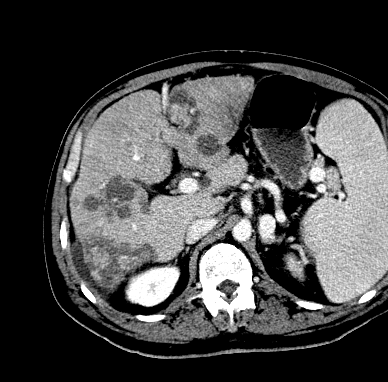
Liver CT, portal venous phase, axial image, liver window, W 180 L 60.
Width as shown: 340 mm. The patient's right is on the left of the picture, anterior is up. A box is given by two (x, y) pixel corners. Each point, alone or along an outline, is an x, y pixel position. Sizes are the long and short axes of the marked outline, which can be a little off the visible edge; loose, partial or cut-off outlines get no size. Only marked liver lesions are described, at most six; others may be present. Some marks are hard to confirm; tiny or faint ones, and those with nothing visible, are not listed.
- Findings: There are at least five marked areas on this slice; they are parts of at least two liver lesions. (1a) Large hypoattenuating part, in the right liver lobe, at (104, 261). It is larger on the slices above. (1b) Lobulated hypoattenuating, poorly enhancing part in the right hepatic lobe, at (117, 196). This slice passes near its lower end. (1c) Hypoattenuating part, mainly in the left lobe, at (182, 109). It is larger on the slices above. (2) 23 x 19 mm rounded hypoattenuating lesion in the left hepatic lobe, within (197, 134)-(221, 155). (1d) Hypoattenuating part in the right liver lobe, at (145, 207). This slice passes near its lower end.
- Appearance: Part 1a's attenuation is about 55 HU; the adjacent liver is about 85 HU. It enhances only in part, measuring from about 15 to 85 HU.
- Impression: Multiple liver lesions in both lobes. All are hypoattenuating to the liver.